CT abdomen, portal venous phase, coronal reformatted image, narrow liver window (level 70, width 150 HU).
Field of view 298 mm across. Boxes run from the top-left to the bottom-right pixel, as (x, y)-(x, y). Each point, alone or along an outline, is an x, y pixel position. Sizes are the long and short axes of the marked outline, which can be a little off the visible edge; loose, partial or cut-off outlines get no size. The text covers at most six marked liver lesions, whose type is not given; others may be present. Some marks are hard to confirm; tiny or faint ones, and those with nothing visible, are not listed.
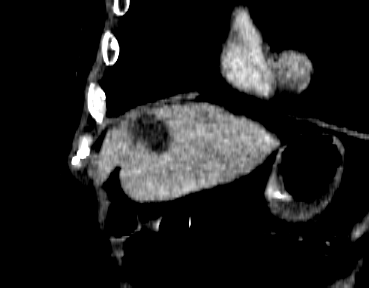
Findings: A hypoattenuating focal lesion is seen in the liver; it measures about 40 x 31 mm on this plane. It is hypoattenuating to the liver parenchyma by about 65 HU (20 versus 85 HU). It lies within (126, 111)-(171, 154).
IMPRESSION: Hypoattenuating focal lesion in the liver, 4.0 cm on this plane.